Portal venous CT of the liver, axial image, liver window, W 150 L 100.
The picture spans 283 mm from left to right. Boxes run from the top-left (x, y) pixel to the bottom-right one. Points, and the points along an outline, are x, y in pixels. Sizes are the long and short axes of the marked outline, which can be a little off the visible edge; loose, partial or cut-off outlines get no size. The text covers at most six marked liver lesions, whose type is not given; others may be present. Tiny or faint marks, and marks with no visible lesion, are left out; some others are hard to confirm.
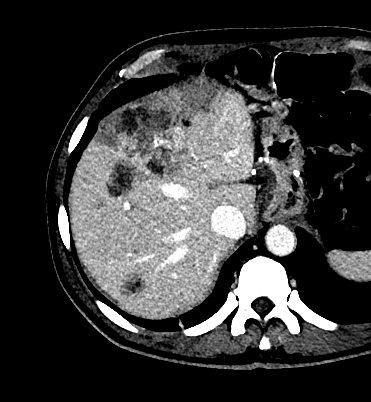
At least two marked liver lesions are seen on this slice. (1) Large lobulated hypoattenuating mass lesion mostly in the right hepatic lobe, at (143, 134). (2) Hypoattenuating lesion, 18 x 14 mm, in the right hepatic lobe, toward the back, outline 133,275 139,276 143,280 144,286 139,292 127,294 123,291 123,286 125,281. Lesion 1's attenuation is about 75 HU; the adjacent liver is about 115 HU. It shows heterogeneous contrast enhancement, from about 40 to 125 HU. Its outline is notched, as when neighboring lesions touch.